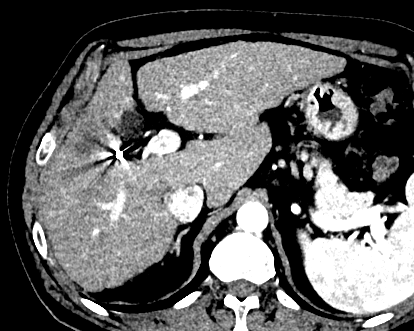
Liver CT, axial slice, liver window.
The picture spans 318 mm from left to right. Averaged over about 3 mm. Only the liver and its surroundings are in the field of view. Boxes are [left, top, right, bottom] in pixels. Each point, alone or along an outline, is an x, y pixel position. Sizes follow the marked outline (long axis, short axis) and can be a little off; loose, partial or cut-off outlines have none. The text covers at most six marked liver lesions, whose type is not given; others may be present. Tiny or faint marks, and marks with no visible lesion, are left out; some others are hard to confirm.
On this image: This slice shows an ovoid hypoattenuating lesion in the right lobe, about 28 by 21 mm. It measures about 35 HU against about 60 HU in the liver around it. Its edge follows 90,122 93,122 98,126 99,132 103,136 103,146 87,156 79,155 75,151 73,145 78,139 78,134 80,130.
IMPRESSION: Ovoid hypoattenuating lesion in the right lobe, 2.8 cm on this slice.